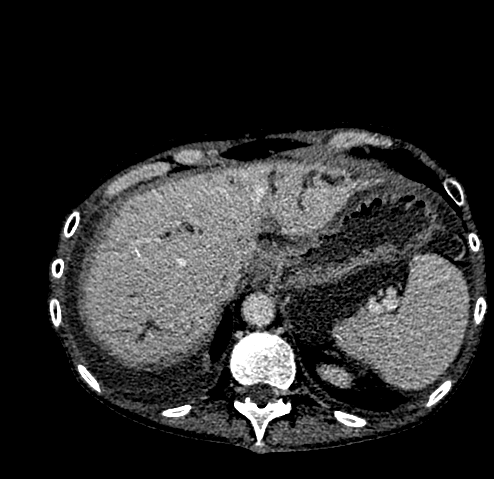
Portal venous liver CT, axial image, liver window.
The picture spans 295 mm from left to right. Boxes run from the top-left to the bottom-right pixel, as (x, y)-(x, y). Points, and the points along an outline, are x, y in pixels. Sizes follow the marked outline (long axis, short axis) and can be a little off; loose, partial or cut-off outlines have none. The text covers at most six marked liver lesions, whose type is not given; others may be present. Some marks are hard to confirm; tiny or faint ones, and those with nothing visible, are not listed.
- Findings: Two focal liver lesions are marked on this slice. (1) 1.3 x 1.1 cm rounded hypoattenuating lesion in the left liver lobe, within (259, 215)-(280, 232). (2) Hypoattenuating, poorly enhancing lesion in the left hepatic lobe, at (356, 173). This slice passes near its upper end.
- Appearance: Lesion 1 is hypoattenuating to the liver parenchyma by about 35 HU (65 versus 100 HU).
- Impression: Multiple liver lesions in the left lobe.